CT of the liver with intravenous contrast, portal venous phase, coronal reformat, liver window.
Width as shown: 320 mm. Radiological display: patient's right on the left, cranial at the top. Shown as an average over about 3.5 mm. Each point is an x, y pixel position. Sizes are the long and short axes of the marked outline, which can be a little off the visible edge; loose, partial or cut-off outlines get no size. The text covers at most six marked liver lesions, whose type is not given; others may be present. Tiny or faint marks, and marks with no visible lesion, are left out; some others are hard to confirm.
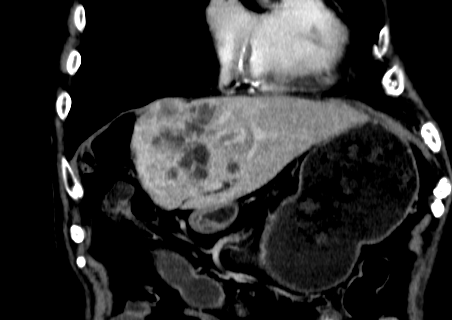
A large hypoattenuating mass is seen in the liver. Its attenuation is about 90 HU; the adjacent liver is about 110 HU. It shows heterogeneous contrast enhancement, from about 40 to 120 HU. Location on the image: (185, 126).